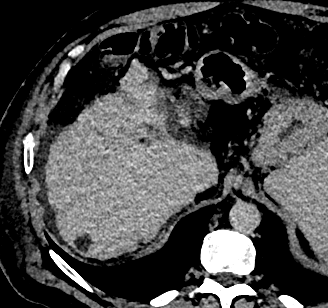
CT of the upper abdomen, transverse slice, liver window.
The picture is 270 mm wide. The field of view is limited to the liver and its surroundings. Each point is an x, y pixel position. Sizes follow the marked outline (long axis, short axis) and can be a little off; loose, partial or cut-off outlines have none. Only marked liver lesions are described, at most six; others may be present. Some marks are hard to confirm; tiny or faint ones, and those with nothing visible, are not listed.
Description: This slice shows a rounded hypoattenuating lesion in the right liver lobe, toward the back, about 1.5 x 1.4 cm. Its attenuation is about 5 HU; the adjacent liver is about 75 HU. It is well circumscribed.
Impression: Rounded hypoattenuating lesion, 1.5 cm, in the right liver lobe.